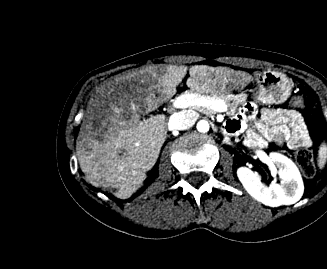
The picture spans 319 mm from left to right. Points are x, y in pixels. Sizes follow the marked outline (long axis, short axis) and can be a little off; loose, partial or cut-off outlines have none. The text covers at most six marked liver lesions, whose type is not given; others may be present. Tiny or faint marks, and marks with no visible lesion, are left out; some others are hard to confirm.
CT abdomen, transverse slice, liver window, W 200 L 90.
On this image: This slice shows at least three marked liver lesions. (1) Large hypoattenuating lesion, mostly in the right hepatic lobe, at (114, 106). (2) Round hypoattenuating focal lesion, 12 by 11 mm, in the right liver lobe, at (120, 152). (3) Hypoattenuating lesion, in the liver, abutting the liver capsule, at (160, 68). Lesion 1 is hypoattenuating to the liver parenchyma by about 40 HU (65 versus 105 HU).
Conclusion: Multiple liver lesions. All are hypoattenuating to the liver.